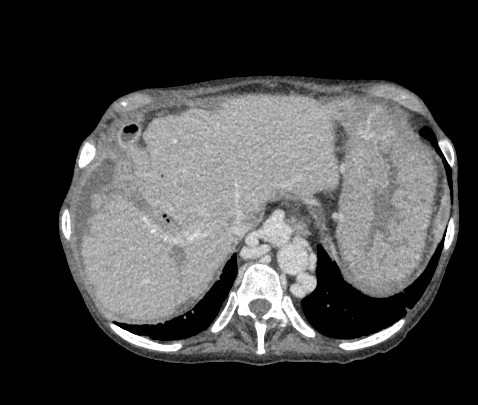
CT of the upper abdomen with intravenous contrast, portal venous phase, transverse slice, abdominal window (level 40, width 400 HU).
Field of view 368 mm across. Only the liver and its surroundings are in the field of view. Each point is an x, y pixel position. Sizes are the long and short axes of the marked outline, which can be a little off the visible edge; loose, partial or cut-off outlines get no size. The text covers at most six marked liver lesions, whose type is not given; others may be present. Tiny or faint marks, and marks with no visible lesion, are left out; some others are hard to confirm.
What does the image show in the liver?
This slice shows an oval hypoattenuating, poorly enhancing focal lesion in the right lobe. It is larger on the slices above.
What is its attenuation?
It is hypoattenuating to the liver parenchyma by about 50 HU (55 versus 105 HU).
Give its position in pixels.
Location on the image: (177, 253).